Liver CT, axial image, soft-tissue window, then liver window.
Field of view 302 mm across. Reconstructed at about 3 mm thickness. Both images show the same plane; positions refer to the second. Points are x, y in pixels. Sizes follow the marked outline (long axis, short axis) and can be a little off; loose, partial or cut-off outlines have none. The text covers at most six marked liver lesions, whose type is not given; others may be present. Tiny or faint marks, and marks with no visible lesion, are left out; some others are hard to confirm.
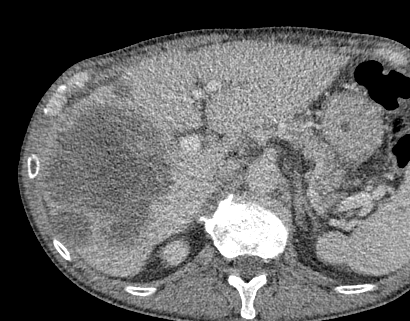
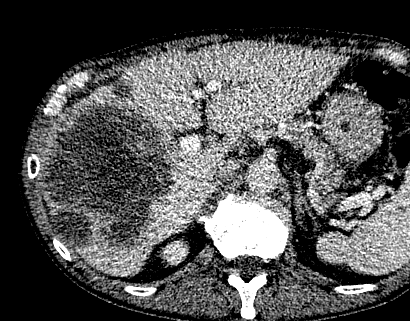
FINDINGS: This slice shows three marked areas, which belong to two liver lesions. (1a) Hypoattenuating part, 10.8 x 9.5 cm, in the right lobe, at (110, 162). (1b) 3.4 x 2.6 cm hypoattenuating part in the right hepatic lobe, posteriorly, at (75, 228). (2) 1.5 x 1.3 cm round hypoattenuating lesion in the right liver lobe, toward the front, at (122, 90). Part 1a's attenuation is about 35 HU; the adjacent liver is about 85 HU.
Impression: Multiple liver lesions in the right lobe, up to 10.8 cm here. All are hypoattenuating to the liver.